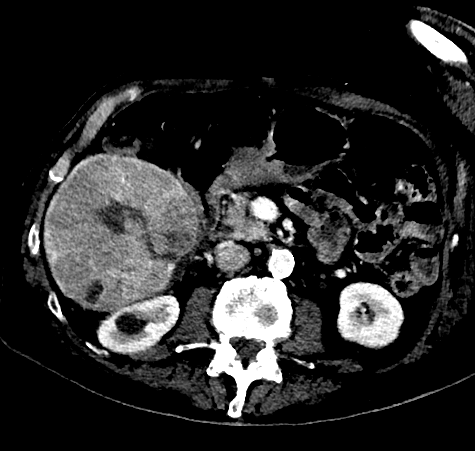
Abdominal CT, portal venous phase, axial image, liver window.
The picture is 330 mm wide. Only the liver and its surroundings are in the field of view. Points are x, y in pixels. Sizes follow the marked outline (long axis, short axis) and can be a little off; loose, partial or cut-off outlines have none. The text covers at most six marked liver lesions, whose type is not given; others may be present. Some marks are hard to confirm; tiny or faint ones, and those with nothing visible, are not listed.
On this image: Rounded lesion mainly in the right lobe, abutting the liver capsule, about 110 x 104 mm. It shows heterogeneous contrast enhancement, from about 45 to 100 HU.
Summary: Rounded lesion, 11.0 cm, mainly in the right lobe.